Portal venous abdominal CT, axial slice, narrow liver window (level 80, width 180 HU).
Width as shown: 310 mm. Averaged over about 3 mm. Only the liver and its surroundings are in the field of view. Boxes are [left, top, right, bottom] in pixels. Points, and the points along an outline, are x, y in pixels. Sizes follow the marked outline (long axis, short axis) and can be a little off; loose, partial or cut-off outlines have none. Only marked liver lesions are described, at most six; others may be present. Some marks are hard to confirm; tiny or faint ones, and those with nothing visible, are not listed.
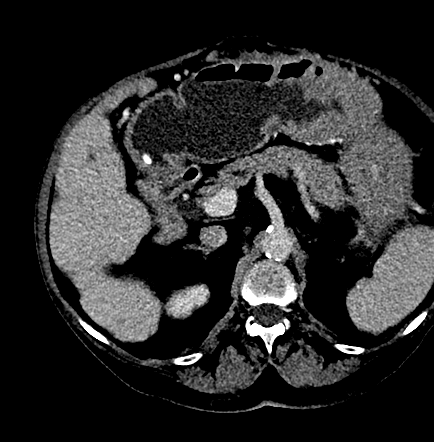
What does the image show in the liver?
A hypoattenuating focal lesion is seen in the right hepatic lobe; it measures about 0.6 cm on this slice. At this size it is too small to characterize.
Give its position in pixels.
It lies within [88, 153, 95, 160].